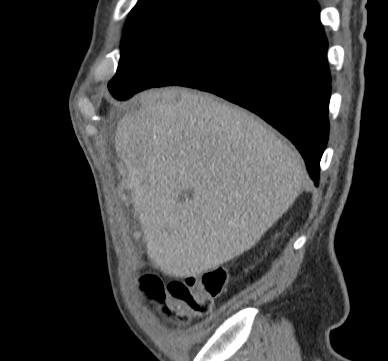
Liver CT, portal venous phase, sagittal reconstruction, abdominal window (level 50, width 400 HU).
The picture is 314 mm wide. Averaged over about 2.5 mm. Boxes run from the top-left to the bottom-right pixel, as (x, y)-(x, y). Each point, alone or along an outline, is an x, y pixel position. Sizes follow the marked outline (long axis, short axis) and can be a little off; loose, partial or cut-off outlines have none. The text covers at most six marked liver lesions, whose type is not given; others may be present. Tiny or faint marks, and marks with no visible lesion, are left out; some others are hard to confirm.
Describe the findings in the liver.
An ovoid hypoattenuating lesion is seen in the right liver lobe; it measures about 1.7 x 1.0 cm on this plane.
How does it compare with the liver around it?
It measures about 30 HU against about 80 HU in the liver around it.
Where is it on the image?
Outline: (190, 187) (193, 188) (194, 190) (193, 197) (188, 198) (183, 202) (178, 202) (177, 197) (181, 190).